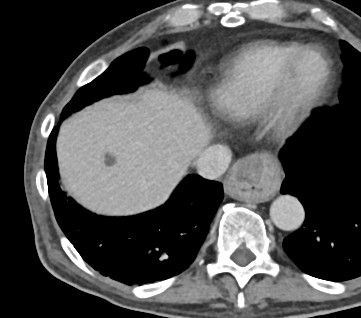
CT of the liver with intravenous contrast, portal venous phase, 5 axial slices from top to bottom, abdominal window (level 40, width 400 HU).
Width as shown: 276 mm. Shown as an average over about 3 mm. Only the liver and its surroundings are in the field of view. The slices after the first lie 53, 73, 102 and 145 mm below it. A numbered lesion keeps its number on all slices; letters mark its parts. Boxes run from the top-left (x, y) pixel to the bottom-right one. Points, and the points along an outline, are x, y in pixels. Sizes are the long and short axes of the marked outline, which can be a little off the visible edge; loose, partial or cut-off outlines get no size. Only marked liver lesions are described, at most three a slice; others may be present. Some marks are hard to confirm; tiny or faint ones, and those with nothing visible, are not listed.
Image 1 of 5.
(1) This slice shows a rounded hypoattenuating focal lesion in the right lobe, about 10 x 10 mm. Its attenuation is about 15 HU; the adjacent liver is about 105 HU. Its margin is well defined. Location on the image: (104, 153) to (115, 165).
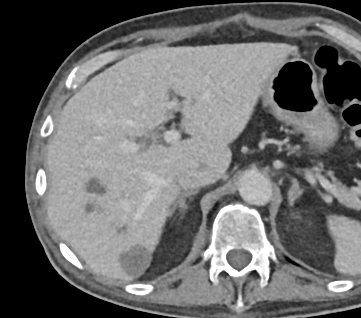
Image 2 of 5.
Five marked liver lesions are seen on this slice. (2) 25 x 23 mm rounded poorly enhancing, hypoattenuating lesion in the right liver lobe, toward the back, subcapsular, within (118, 245) to (150, 275). (3) 17 x 12 mm ovoid hypoattenuating focal lesion in the right liver lobe, within (85, 178) to (105, 194). (4) Hypoattenuating focal lesion, in the right lobe, at (90, 207). It is larger on the slices above. Lesion 2 measures about 40 HU against about 105 HU in the liver around it.
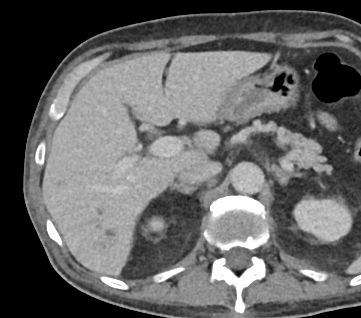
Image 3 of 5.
This slice shows two marked liver lesions. (5) Hypoattenuating, poorly enhancing focal lesion, in the right hepatic lobe, posteriorly, at (110, 234). (6) 4 mm hypoattenuating lesion in the right hepatic lobe, posteriorly, within (98, 210) to (101, 213). At this size, lesion 6 is too small to characterize. Lesion 5 is hypoattenuating to the liver parenchyma by about 55 HU (45 versus 100 HU). It is well defined.
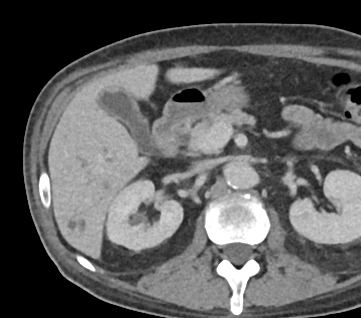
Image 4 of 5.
Two focal liver lesions are marked on this slice. (7) 14 x 10 mm oval poorly enhancing, hypoattenuating lesion in the right hepatic lobe, posteriorly, within (68, 219) to (85, 231). (8) Hypoattenuating focal lesion, in the right hepatic lobe, at (106, 185). It is larger on the slices above. Lesion 7's attenuation is about 45 HU; the adjacent liver is about 100 HU. Its margin is well defined.
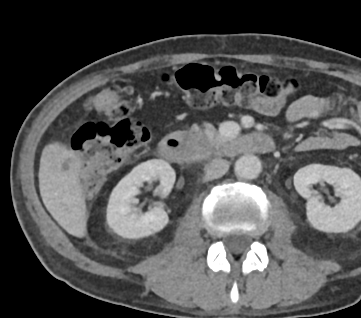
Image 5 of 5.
(9) This slice shows a hypoattenuating, poorly enhancing lesion in the right hepatic lobe, about 11 x 8 mm. Its attenuation is about 50 HU; the adjacent liver is about 90 HU. Location on the image: (61, 158) to (72, 170).
Impression: More than 15 liver lesions are marked in the scan. The largest is 2.5 x 2.4 x 2.3 cm in extent (transverse x anteroposterior x craniocaudal), about 6.6 mL.